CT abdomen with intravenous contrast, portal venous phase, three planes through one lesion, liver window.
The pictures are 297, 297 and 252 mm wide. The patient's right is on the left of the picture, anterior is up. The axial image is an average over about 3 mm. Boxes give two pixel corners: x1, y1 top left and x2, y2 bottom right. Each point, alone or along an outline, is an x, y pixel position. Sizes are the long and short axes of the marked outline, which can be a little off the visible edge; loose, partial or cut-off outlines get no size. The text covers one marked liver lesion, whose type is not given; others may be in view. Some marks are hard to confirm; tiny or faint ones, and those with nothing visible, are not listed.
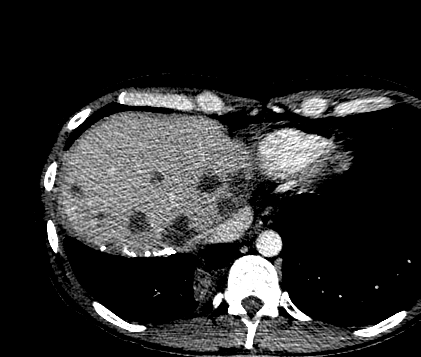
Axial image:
There is a round hypoattenuating lesion in the liver, measuring about 25 by 21 mm. It measures about 30 HU against about 80 HU in the liver around it. Its edge follows 181,215 185,216 189,220 195,231 195,235 181,246 170,247 163,240 162,236 164,229 172,220.
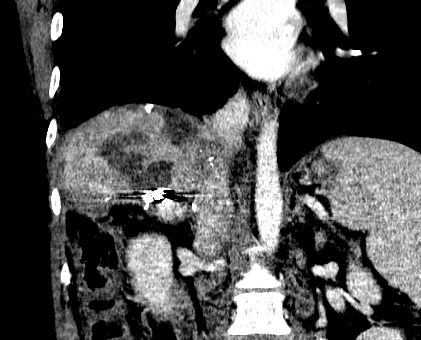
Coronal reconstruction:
27 by 23 mm. Outline: 168,109 184,113 192,119 195,125 194,135 183,144 172,144 163,132 163,115 164,112.
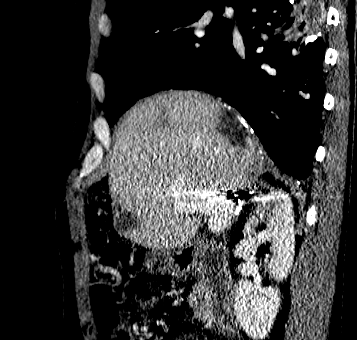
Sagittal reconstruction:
30 by 19 mm. Its edge follows 223,109 231,109 232,111 236,112 247,129 246,142 243,147 238,147 237,145 231,144 226,137 217,131 219,116.
Conclusion: The lesion has a longest axial diameter of 25 mm over all slices, spans 29 mm from top to bottom and holds about 6.7 mL.